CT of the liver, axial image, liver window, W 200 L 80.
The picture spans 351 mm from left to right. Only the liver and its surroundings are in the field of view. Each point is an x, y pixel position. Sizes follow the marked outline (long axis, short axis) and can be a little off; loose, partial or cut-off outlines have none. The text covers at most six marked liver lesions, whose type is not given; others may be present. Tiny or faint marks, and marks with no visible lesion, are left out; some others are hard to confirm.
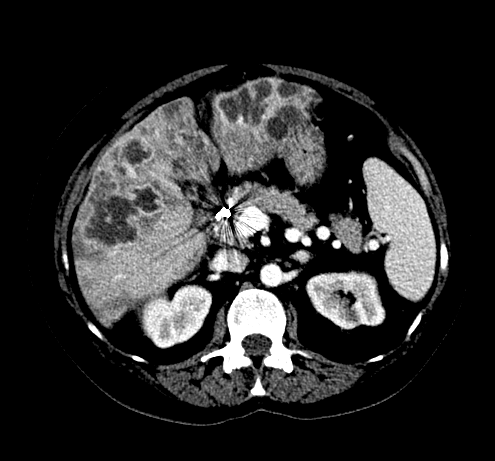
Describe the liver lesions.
There are six marked areas on this slice; they are parts of two liver lesions. (1a) Large hypoattenuating part in the left liver lobe, at (289, 105). (2a) 6.0 x 5.0 cm hypoattenuating part in the right liver lobe, at (112, 218). (1b) Lobulated hypoattenuating part, in the liver, subcapsular, at (187, 146). (1c) Hypoattenuating part mostly in the right hepatic lobe, at (129, 154). (2b) Hypoattenuating part, in the right liver lobe, at (169, 200). (2c) Hypoattenuating part in the right hepatic lobe, toward the back, at (121, 302).
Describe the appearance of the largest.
Part 1a is hypoattenuating to the liver parenchyma by about 60 HU (45 versus 105 HU). It is heterogeneous, ranging from about 15 to 105 HU.